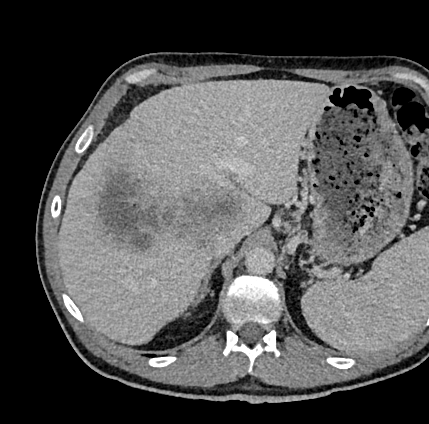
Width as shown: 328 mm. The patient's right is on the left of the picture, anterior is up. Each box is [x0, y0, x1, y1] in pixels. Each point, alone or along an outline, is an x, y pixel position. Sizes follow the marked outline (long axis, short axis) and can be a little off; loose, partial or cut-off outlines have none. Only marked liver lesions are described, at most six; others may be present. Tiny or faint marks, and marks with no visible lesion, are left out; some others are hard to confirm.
Abdominal CT, portal venous phase, transverse slice, soft-tissue window.
{"findings": "This slice shows a hypoattenuating mass lesion in the liver, about 117 by 62 mm overall.", "appearance": "It is hypoattenuating to the liver parenchyma by about 40 HU (50 versus 90 HU). It is partially enhancing, ranging from about 15 to 80 HU. It could be a cluster of lesions or two adjacent lesions that have merged.", "position": "Its bounding box is [94, 166, 245, 251].", "impression": "Hypoattenuating mass lesion, 11.7 cm, in the liver."}